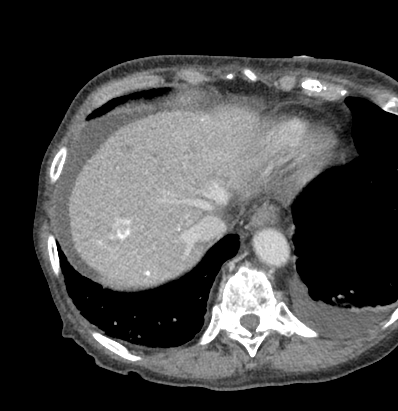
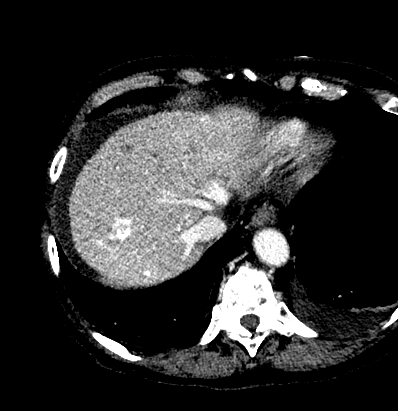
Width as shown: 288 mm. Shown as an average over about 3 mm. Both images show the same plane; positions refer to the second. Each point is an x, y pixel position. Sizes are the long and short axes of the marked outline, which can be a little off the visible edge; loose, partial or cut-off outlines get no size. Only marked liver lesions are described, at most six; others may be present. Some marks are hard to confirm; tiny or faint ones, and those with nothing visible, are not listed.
CT of the liver, portal venous phase, axial image, shown in an abdominal window and a narrow liver window.
This slice shows two marked liver lesions. (1) Rounded hyperattenuating lesion, 20 x 17 mm, in the right lobe, at (120, 228). (2) Hypoattenuating lesion, 4 mm, in the right lobe, toward the front, at (128, 148). Lesion 2 is too small to characterize. Lesion 1 is hyperattenuating to the liver parenchyma by about 40 HU (145 versus 105 HU).